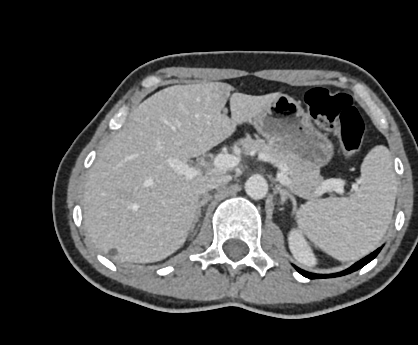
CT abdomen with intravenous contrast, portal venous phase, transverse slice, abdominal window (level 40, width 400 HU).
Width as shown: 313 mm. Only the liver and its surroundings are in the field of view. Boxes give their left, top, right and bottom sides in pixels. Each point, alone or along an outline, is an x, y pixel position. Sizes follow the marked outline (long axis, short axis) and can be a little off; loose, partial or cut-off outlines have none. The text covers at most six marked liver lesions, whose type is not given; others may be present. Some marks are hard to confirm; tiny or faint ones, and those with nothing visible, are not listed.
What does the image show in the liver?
Hypoattenuating focal lesion in the right liver lobe, posteriorly, about 8 mm.
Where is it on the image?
Position: left=108, top=248, right=117, bottom=256.